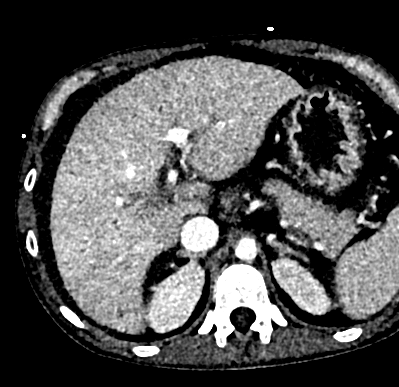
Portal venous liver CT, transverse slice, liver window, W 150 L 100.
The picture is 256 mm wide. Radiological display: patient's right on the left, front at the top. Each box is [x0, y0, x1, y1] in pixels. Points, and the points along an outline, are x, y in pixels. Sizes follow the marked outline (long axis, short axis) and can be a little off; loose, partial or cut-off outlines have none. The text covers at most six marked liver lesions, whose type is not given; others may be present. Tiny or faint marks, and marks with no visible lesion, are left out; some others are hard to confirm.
Findings: A hypoattenuating focal lesion is seen in the right lobe, posteriorly; it measures about 5 mm on this slice. It is too small to characterize. Location on the image: [118, 310, 123, 316].
Conclusion: Hypoattenuating focal lesion in the right lobe, 5 mm on this slice.